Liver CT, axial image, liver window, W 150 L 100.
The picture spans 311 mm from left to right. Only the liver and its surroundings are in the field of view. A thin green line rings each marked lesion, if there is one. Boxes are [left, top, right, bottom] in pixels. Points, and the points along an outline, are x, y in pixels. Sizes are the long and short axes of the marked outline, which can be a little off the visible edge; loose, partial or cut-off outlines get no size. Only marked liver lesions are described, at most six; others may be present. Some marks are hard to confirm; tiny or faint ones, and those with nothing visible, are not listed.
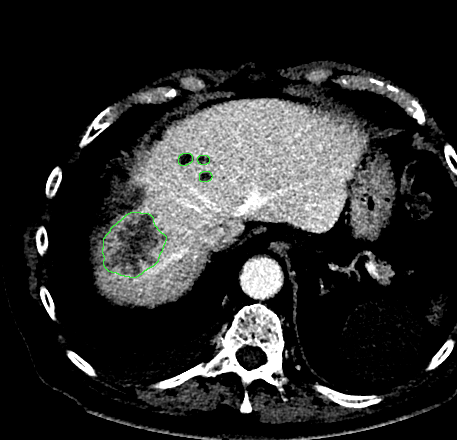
This slice shows four marked liver lesions. (1) 4.7 x 3.8 cm hypoattenuating mass in the right hepatic lobe, at (133, 245). (2) Oval hypoattenuating focal lesion, 1.0 x 0.7 cm, in the liver, at (184, 159). (3) 0.8 x 0.6 cm hypoattenuating focal lesion in the liver, at (205, 176). (4) Hypoattenuating lesion, 0.8 x 0.6 cm, in the left liver lobe, at (202, 159). Lesions 3 and 4 are too small to characterize. Lesion 1 is hypoattenuating to the liver parenchyma by about 50 HU (70 versus 120 HU). Its attenuation is heterogeneous, from about 45 to 110 HU.